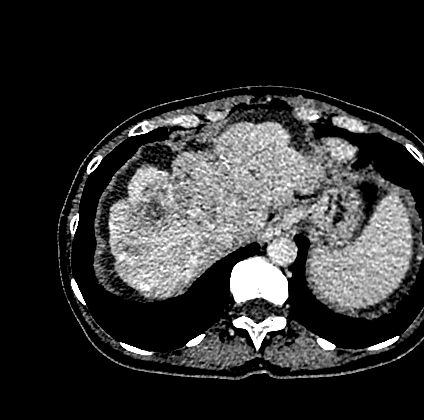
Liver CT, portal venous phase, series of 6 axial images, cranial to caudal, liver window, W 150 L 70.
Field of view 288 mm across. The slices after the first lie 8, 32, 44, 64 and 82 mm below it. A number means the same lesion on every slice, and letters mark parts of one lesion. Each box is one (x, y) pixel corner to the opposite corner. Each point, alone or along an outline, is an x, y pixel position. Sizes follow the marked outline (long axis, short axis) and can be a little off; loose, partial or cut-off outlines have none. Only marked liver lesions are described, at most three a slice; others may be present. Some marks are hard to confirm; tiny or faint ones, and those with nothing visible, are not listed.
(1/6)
(1) There is a lesion with heterogeneous enhancement mostly in the right hepatic lobe. It ranges from about 45 to 115 HU. Position: (165, 200).
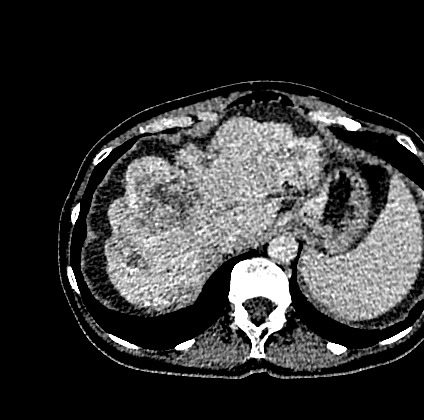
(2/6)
(1) A large hypoattenuating mass lesion is seen mainly in the right lobe. It is hypoattenuating to the liver parenchyma by about 20 HU (75 versus 95 HU). It shows heterogeneous contrast enhancement, from about 40 to 110 HU. Location on the image: (162, 198).
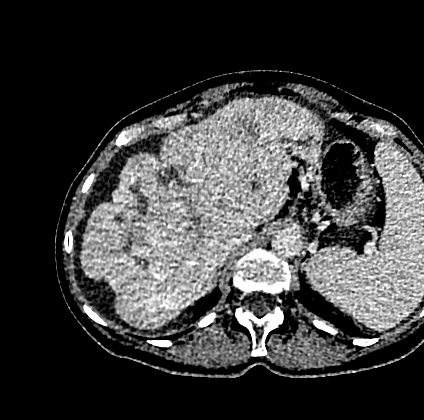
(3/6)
There are at least four marked areas on this slice; they are parts of at least three liver lesions. (1a) Large hypoattenuating part mainly in the right lobe, at (162, 183). (2) Hypoattenuating lesion, in the left lobe, at (247, 129). (1b) Hypoattenuating part, in the right hepatic lobe, at (187, 204). Part 1a measures about 75 HU against about 95 HU in the liver around it. It is partially enhancing, ranging from about 30 to 105 HU.
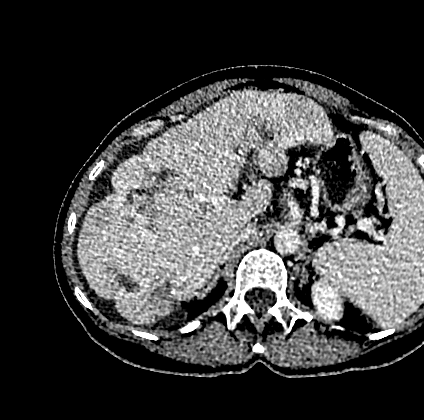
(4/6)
At least four marked liver lesions are seen on this slice. (1) Hypoattenuating lesion in the right hepatic lobe, at (141, 200). (3) Poorly enhancing, hypoattenuating lesion, 2.1 x 1.1 cm, in the right lobe, within (113, 270) to (138, 291). (2) Hypoattenuating lesion in the left liver lobe, at (252, 128). Lesion 1 measures about 70 HU against about 100 HU in the liver around it. It is partially enhancing, ranging from about 25 to 100 HU.
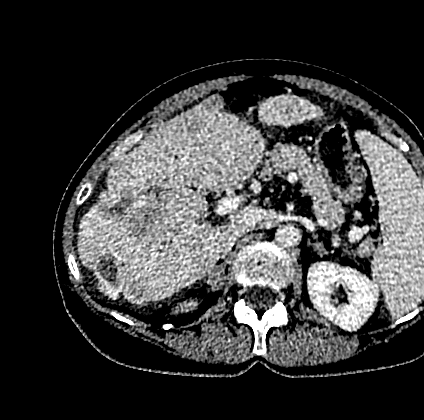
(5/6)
Two marked liver lesions are seen on this slice. (1) Hypoattenuating mass lesion in the right hepatic lobe, at (144, 216). (4) 2.0 x 1.4 cm oval hypoattenuating lesion in the right liver lobe, within (97, 256) to (117, 283). Lesion 1's attenuation is about 75 HU; the adjacent liver is about 95 HU. It shows heterogeneous contrast enhancement, from about 45 to 105 HU.
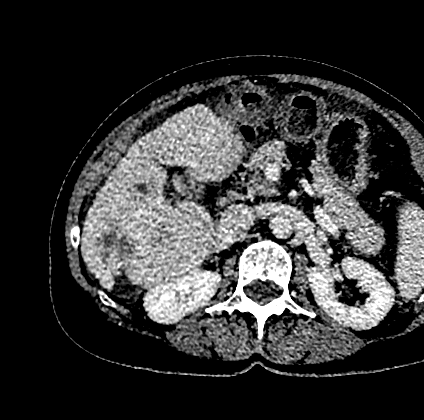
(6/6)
Two focal liver lesions are marked on this slice. (5) Hypoattenuating, poorly enhancing focal lesion, in the right hepatic lobe, at (110, 240). (1) Poorly enhancing, hypoattenuating lesion, in the right lobe, at (140, 190). It is larger on the slices above. Lesion 5's attenuation is about 50 HU; the adjacent liver is about 95 HU.
Impression: These slices show seven marked liver lesions in both lobes.